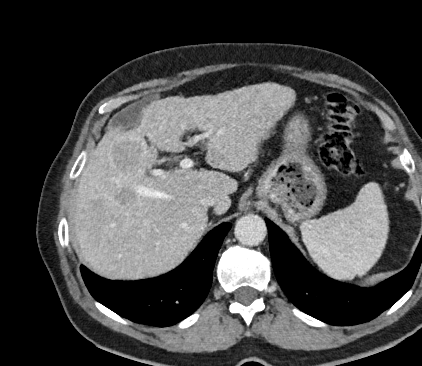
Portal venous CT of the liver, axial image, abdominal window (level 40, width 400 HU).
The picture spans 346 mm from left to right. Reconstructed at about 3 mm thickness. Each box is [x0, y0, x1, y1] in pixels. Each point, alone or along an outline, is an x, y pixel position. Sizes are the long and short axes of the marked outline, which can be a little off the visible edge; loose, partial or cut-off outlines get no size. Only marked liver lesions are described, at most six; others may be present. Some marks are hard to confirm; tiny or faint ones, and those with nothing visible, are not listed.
{"findings": "Three focal liver lesions are marked on this slice. (1) Hypoattenuating focal lesion, 26 x 26 mm, in the liver, within [112, 141, 141, 171]. (2) 16 x 13 mm hypoattenuating focal lesion in the liver, within [116, 188, 134, 204]. (3) Hypoattenuating lesion, in the liver, at (95, 203). This slice passes near its lower end.", "appearance": "Lesion 1 measures about 90 HU against about 115 HU in the liver around it.", "impression": "Three liver lesions, the largest 2.6 cm on this slice. All are hypoattenuating to the liver."}